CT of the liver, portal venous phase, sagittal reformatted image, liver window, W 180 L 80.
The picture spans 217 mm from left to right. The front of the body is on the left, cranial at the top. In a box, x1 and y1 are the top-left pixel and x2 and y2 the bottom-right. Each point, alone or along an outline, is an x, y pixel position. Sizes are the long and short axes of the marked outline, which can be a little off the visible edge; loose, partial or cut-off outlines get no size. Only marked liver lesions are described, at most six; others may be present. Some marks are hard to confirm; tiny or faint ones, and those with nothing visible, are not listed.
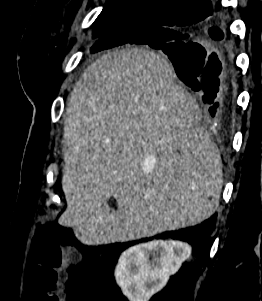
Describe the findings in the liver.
This plane shows a hypoattenuating lesion in the right lobe, about 12 x 8 mm.
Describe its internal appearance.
It is hypoattenuating to the liver parenchyma by about 75 HU (10 versus 85 HU). It is well circumscribed.
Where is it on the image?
Position: x1=108 y1=196 x2=117 y2=209.